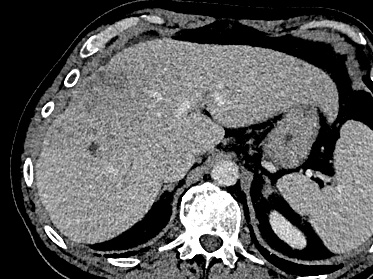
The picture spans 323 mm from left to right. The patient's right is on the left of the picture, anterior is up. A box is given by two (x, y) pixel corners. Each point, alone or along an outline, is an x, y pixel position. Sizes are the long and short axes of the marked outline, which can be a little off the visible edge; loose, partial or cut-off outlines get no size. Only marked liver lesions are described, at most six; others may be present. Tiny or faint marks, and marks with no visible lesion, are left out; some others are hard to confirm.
Liver CT, transverse slice, narrow liver window (level 70, width 200 HU).
Findings: This slice shows two marked liver lesions. (1) Mildly hypoattenuating mass lesion mainly in the right lobe, at (94, 92). (2) 1.0 x 1.0 cm hypoattenuating lesion in the right liver lobe, within (88, 143)-(98, 154). Lesion 1 is hypoattenuating to the liver parenchyma by about 10 HU (65 versus 75 HU).
Summary: Multiple liver lesions in the right lobe.